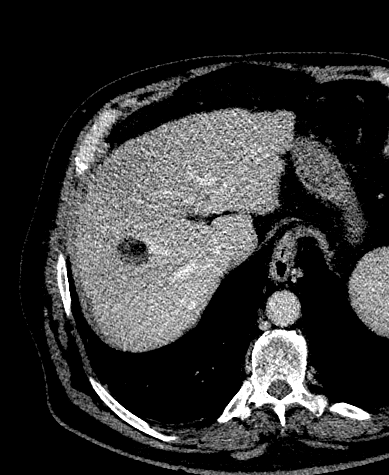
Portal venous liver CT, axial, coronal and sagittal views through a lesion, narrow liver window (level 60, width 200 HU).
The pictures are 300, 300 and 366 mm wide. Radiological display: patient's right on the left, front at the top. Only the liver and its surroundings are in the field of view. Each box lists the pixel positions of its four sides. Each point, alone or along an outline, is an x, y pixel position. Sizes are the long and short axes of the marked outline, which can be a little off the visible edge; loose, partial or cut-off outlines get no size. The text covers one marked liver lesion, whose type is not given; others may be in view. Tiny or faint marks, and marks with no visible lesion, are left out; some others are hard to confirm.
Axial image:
There is a hypoattenuating focal lesion in the right liver lobe, measuring about 25 x 22 mm. It measures about 10 HU against about 75 HU in the liver around it. It is heterogeneous. It lies within left=117, top=238, right=147, bottom=267.
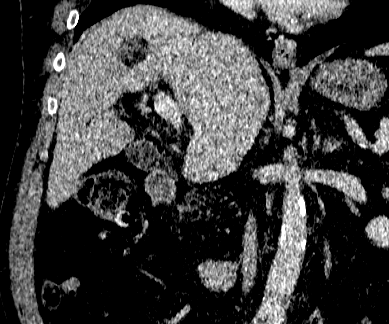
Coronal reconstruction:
26 x 24 mm. Position: left=118, top=36, right=147, bottom=65.
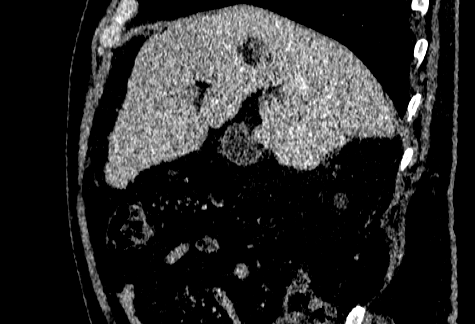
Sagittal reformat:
27 x 23 mm. Its bounding box is left=237, top=36, right=270, bottom=65.
IMPRESSION: The lesion is 2.4 x 2.6 x 2.3 cm in extent (transverse x anteroposterior x craniocaudal), about 6.5 mL.